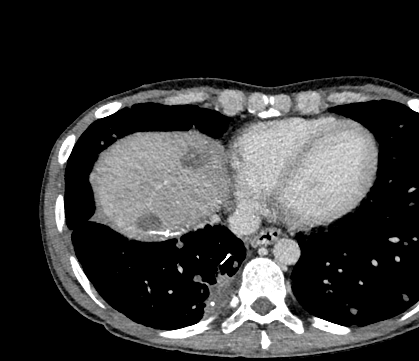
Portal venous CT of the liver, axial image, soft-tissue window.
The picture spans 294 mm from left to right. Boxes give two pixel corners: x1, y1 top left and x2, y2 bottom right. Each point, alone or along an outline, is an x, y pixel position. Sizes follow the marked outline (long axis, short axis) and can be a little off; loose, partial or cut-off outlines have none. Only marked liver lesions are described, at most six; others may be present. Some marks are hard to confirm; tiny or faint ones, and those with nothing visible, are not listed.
Findings: This slice shows two marked areas that join into one lesion outside it. (1a) Hypoattenuating, poorly enhancing part, in the liver, at (196, 158). It is larger on the slices below. (1b) Oval hypoattenuating part, in the right lobe, posteriorly, at (149, 222). This slice passes near its upper end. Part 1a is hypoattenuating to the liver parenchyma by about 45 HU (50 versus 95 HU).